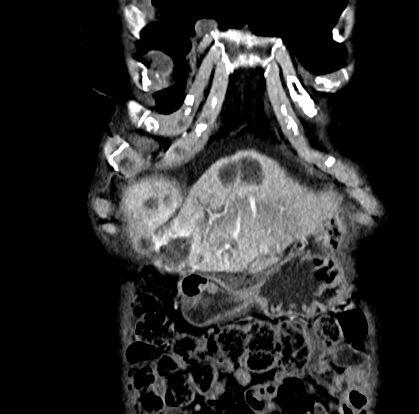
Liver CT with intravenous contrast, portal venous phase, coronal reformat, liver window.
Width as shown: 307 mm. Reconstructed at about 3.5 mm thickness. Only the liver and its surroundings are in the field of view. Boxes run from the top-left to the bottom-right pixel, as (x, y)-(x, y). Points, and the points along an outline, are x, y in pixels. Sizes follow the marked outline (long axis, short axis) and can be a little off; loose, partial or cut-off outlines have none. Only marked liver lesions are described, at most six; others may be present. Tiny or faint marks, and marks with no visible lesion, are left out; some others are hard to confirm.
There are four marked areas on this plane; they are parts of three liver lesions. (1) 3.4 x 2.2 cm hypoattenuating, poorly enhancing lesion in the left hepatic lobe, within (218, 156)-(263, 186). (2) Lobulated hypoattenuating, poorly enhancing mass in the liver, 3.8 x 2.2 cm overall, within (139, 239)-(189, 267). (3a) Ovoid poorly enhancing, hypoattenuating part, in the liver, at (151, 203). This plane passes near its edge. (3b) Hypoattenuating part, in the liver, at (166, 199). Only its margin lies in this plane. Lesion 1's attenuation is about 50 HU; the adjacent liver is about 105 HU.